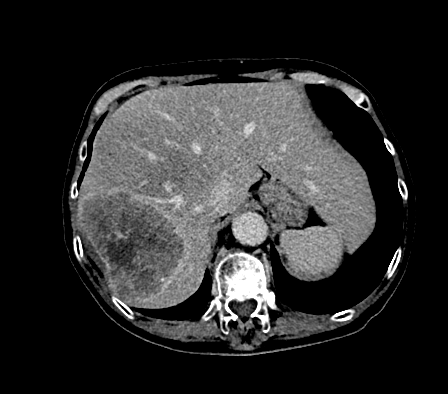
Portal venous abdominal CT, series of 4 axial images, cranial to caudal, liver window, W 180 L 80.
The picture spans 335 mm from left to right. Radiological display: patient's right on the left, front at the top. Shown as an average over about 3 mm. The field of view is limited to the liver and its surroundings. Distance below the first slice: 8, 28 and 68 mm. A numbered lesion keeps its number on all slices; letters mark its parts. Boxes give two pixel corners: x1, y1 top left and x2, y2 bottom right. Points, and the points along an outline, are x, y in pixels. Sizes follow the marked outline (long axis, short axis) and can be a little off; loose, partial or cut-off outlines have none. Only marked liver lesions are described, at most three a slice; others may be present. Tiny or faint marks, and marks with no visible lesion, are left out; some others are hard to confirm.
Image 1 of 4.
(1) There is a poorly enhancing, hypoattenuating mass lesion in the right lobe, measuring about 87 by 62 mm. It measures about 55 HU against about 85 HU in the liver around it. Its bounding box is x1=82 y1=193 x2=182 y2=300.
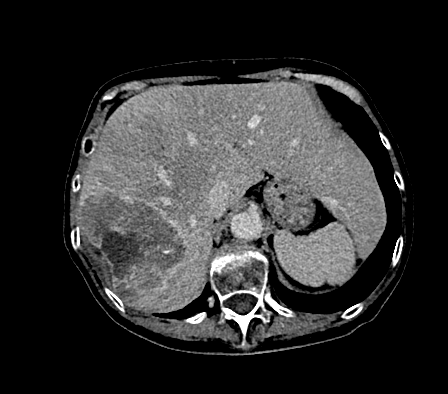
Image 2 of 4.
(1) Hypoattenuating mass lesion in the right lobe, about 92 by 61 mm. It measures about 60 HU against about 85 HU in the liver around it. It enhances only in part, measuring from about 25 to 85 HU. Location on the image: x1=83 y1=193 x2=184 y2=303.
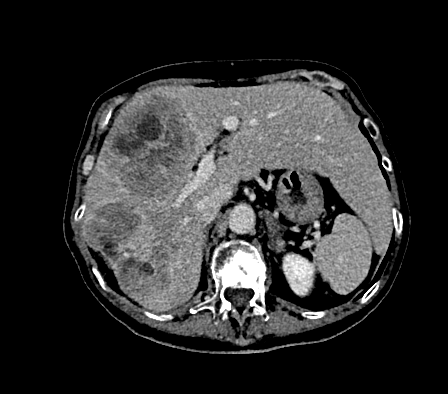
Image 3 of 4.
This slice shows at least two marked liver lesions. (2) 79 by 63 mm hypoattenuating mass lesion in the liver, within x1=106 y1=93 x2=194 y2=197. (1) Large lobulated hypoattenuating lesion, in the right lobe, at (114, 227). Lesion 2 measures about 65 HU against about 85 HU in the liver around it. It enhances only in part, measuring from about 25 to 85 HU.
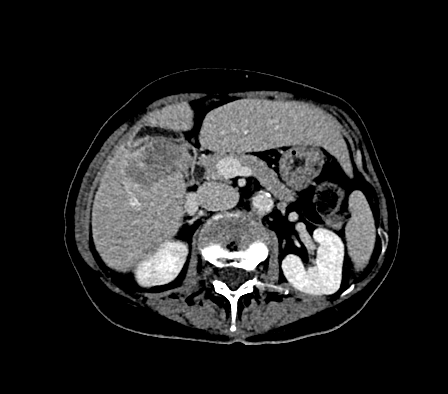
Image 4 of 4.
(2) There is a hypoattenuating mass lesion in the liver. It is larger on the slices above. It is hypoattenuating to the liver parenchyma by about 20 HU (70 versus 90 HU). Position: (162, 158).
Impression: The scan holds two marked liver lesions.